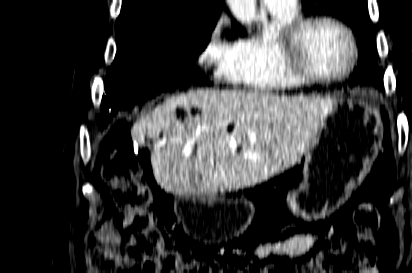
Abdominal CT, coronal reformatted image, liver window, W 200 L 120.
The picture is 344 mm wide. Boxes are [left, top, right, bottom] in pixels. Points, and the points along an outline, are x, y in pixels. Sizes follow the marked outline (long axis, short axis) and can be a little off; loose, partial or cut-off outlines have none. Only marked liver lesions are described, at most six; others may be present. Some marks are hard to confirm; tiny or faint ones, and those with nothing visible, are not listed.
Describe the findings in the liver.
This plane shows three marked liver lesions. (1) Hypoattenuating lesion, 11 x 9 mm, in the liver, within [176, 108, 185, 119]. (2) Hypoattenuating lesion, 9 mm, in the liver, within [191, 108, 200, 116]. (3) Hypoattenuating lesion in the liver, at (148, 140). Lesion 2 is too small to characterize.
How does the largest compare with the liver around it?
Lesion 1 is hypoattenuating to the liver parenchyma by about 125 HU (20 versus 145 HU). It is well circumscribed.